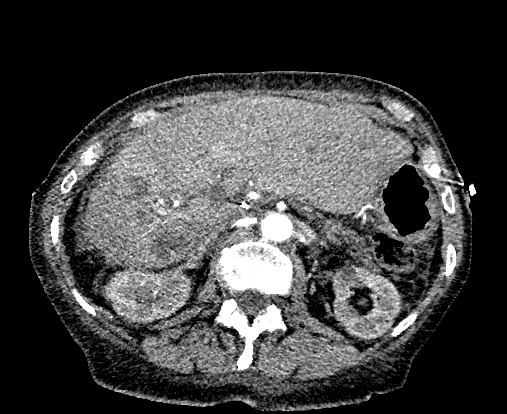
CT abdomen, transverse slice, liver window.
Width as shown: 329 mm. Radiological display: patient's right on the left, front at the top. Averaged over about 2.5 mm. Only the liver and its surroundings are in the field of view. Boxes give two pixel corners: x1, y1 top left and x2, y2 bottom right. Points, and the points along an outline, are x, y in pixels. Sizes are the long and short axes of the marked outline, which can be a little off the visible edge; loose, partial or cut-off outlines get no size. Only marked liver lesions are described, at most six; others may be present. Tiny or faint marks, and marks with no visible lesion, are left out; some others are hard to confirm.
Findings: One marked liver lesion appears as two separate parts on this slice. (1a) Oval part mostly in the right hepatic lobe, at (168, 244). It is larger on the slices above. (1b) Part in the right liver lobe, at (137, 187). This slice passes near its lower end.